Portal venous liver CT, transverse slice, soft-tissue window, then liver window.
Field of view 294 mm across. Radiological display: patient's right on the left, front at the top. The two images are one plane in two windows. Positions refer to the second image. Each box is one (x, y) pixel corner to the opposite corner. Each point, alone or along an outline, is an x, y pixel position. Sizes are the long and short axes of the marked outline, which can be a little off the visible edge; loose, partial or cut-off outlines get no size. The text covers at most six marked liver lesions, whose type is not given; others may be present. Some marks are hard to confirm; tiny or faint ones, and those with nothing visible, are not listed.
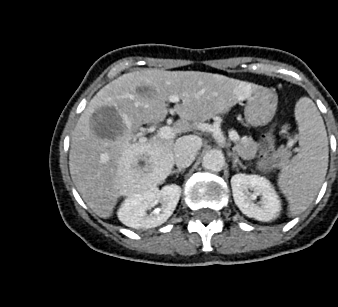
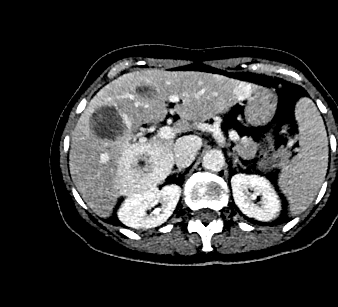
FINDINGS: Four focal liver lesions are marked on this slice. (1) Heterogeneously enhancing mass, mostly in the right hepatic lobe, at (145, 166). (2) 3.2 x 3.0 cm rounded poorly enhancing, hypoattenuating mass lesion in the right liver lobe, within (90, 106) to (125, 140). (3) Ovoid poorly enhancing, hypoattenuating lesion, 1.7 x 1.1 cm, in the liver, within (136, 85) to (154, 98). (4) Hyperattenuating lesion in the left hepatic lobe, at (242, 90). Lesion 1 ranges from about 85 to 150 HU.
IMPRESSION: Multiple liver lesions in both lobes.